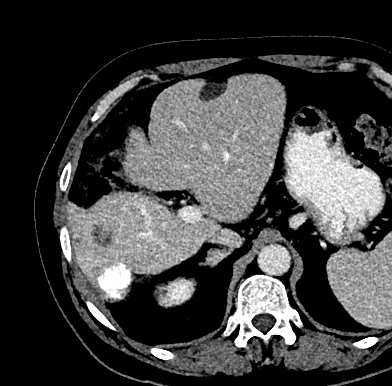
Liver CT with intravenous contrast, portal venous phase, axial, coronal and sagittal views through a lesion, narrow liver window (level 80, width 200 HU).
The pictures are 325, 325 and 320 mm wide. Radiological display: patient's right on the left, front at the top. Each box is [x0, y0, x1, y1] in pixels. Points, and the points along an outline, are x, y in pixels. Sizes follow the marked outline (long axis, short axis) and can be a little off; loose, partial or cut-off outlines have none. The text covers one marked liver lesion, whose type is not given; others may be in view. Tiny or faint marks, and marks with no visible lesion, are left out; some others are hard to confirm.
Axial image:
There is an ovoid poorly enhancing, hypoattenuating lesion in the right lobe, measuring about 2.0 x 1.4 cm. Its attenuation is about 60 HU; the adjacent liver is about 105 HU. Its edge follows 97,225 101,226 104,230 110,234 111,242 108,245 102,246 94,241 92,231 94,227.
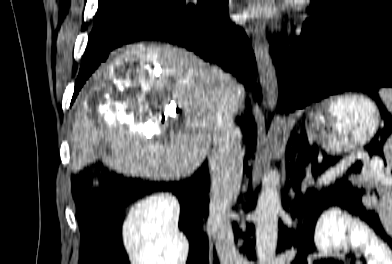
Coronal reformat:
1.6 x 1.6 cm. Its edge follows 103,138 103,140 108,141 108,144 110,145 111,155 103,155 102,158 98,158 97,155 94,155 93,151 94,145 97,144 97,141 102,141.
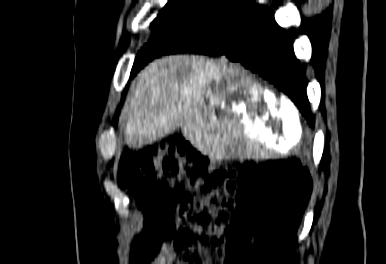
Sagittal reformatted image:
1.9 x 1.5 cm. Its edge follows 240,138 244,138 244,140 246,141 246,148 244,155 241,155 240,158 234,158 233,155 228,155 228,152 226,151 227,145 231,145 232,141 239,141.
Conclusion: The lesion has a longest axial diameter of 20 mm over all slices, spans 18 mm from top to bottom and holds about 2.1 mL.